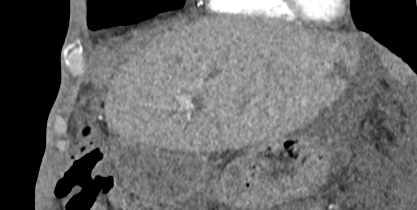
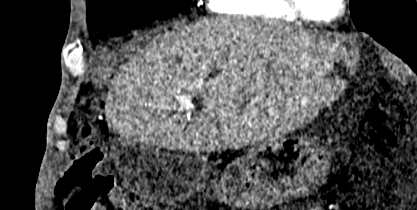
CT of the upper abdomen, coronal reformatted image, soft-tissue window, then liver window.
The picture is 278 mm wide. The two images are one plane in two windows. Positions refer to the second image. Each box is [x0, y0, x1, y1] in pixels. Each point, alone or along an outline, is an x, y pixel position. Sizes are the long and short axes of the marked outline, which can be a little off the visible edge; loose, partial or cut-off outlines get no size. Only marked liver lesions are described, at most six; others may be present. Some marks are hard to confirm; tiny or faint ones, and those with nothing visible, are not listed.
FINDINGS: This plane shows a hypoattenuating lesion in the liver, about 14 by 12 mm. Its attenuation is about 10 HU; the adjacent liver is about 70 HU. Its margin is well defined. Its outline runs through 339,60 344,62 348,68 346,79 338,79 331,74 334,63.
Impression: Hypoattenuating lesion in the liver, 1.4 cm on this plane.